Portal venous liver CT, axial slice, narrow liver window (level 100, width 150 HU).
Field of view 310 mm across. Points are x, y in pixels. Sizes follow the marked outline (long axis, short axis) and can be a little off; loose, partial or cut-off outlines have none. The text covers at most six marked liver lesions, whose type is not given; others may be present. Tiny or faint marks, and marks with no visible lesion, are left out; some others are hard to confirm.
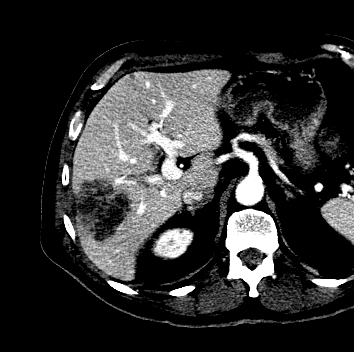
- Findings: This slice shows a hypoattenuating, poorly enhancing mass lesion in the right lobe, about 55 by 52 mm.
- Appearance: Its attenuation is about 50 HU; the adjacent liver is about 115 HU.
- Impression: Hypoattenuating, poorly enhancing mass lesion, 5.5 cm, in the right lobe.